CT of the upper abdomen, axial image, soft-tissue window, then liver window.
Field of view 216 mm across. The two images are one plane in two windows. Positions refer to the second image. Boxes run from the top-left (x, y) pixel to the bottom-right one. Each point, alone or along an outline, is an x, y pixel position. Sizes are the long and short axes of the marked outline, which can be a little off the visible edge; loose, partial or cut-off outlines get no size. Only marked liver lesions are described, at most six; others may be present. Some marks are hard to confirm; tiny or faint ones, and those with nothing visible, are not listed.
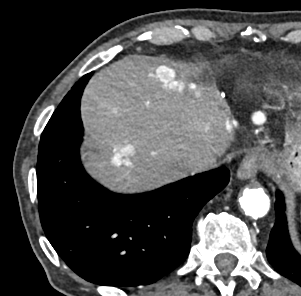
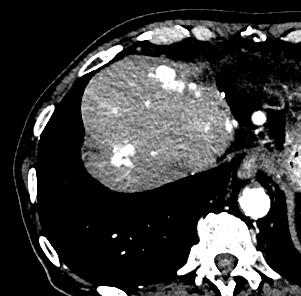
{"findings": "Three focal liver lesions are marked on this slice. (1) Lobulated hyperattenuating focal lesion, 26 x 13 mm overall, in the liver, outline 157,66 167,67 172,70 174,74 173,78 176,79 178,83 184,84 184,90 180,92 177,91 175,87 170,87 168,83 159,83 155,76 155,68. (2) Hyperattenuating focal lesion, 19 x 13 mm, in the right lobe, within (112, 146) to (134, 166). (3) Hyperattenuating focal lesion in the left liver lobe, at (192, 88).", "appearance": "Lesion 1 measures about 180 HU against about 70 HU in the liver around it. It could be a cluster of lesions or two adjacent lesions that have merged.", "impression": "Three liver lesions in both lobes, the largest 2.6 cm on this slice. All are hyperattenuating to the liver."}